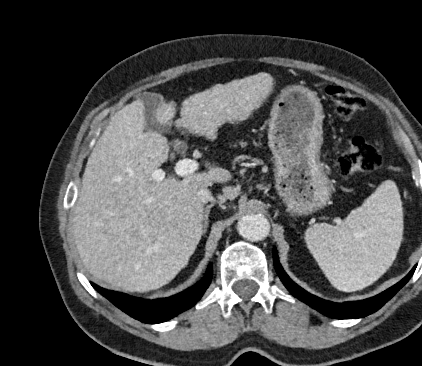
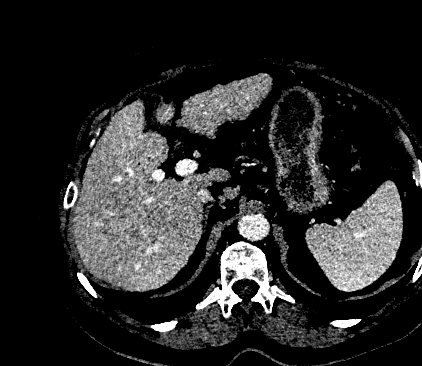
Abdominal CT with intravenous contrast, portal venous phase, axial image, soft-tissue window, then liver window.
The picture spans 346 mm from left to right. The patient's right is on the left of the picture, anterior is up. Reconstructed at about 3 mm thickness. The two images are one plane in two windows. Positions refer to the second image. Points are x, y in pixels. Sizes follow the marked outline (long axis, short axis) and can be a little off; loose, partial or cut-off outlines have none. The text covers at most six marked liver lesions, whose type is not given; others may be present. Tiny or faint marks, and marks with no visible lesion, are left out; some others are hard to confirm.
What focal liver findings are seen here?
Hypoattenuating lesion in the liver, about 9 mm.
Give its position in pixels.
Position: (135, 233).